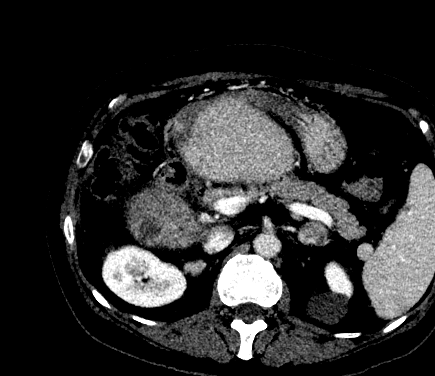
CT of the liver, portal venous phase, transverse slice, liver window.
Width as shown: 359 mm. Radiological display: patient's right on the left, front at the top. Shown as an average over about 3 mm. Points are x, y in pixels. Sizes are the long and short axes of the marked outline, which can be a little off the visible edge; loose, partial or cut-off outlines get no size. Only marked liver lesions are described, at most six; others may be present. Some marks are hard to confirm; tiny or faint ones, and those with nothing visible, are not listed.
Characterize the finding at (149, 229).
Poorly enhancing, hypoattenuating lesion in the right liver lobe. It is larger on the slices above. It measures about 50 HU against about 90 HU in the liver around it.
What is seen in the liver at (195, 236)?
Hypoattenuating lesion in the right lobe. This slice passes near its lower end. It measures about 70 HU against about 100 HU in the liver around it.